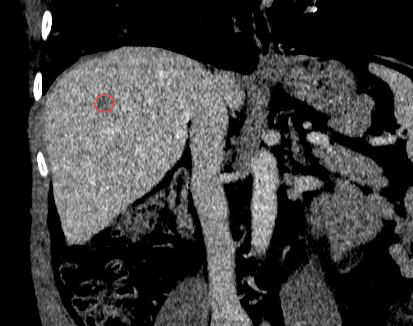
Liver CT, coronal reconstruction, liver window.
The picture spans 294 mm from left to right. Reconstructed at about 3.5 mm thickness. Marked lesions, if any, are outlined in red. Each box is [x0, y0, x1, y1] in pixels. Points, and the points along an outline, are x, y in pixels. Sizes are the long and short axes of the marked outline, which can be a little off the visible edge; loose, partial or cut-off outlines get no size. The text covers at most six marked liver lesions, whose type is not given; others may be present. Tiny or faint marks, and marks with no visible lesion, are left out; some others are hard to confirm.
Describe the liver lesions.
Hypoattenuating focal lesion in the right hepatic lobe, about 1.3 x 1.1 cm.
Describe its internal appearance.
It measures about 75 HU against about 100 HU in the liver around it.